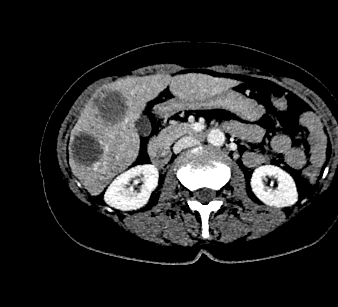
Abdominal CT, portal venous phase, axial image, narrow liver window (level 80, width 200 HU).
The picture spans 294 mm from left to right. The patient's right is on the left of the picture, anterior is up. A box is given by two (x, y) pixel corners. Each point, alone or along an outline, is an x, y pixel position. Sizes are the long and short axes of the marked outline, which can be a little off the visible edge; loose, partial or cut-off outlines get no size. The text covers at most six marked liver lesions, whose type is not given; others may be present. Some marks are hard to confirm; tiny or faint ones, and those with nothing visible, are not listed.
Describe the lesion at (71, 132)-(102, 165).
Rounded hypoattenuating lesion in the right liver lobe, about 30 by 28 mm. It measures about 35 HU against about 95 HU in the liver around it. It is well defined.
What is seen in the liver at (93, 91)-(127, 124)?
Round poorly enhancing, hypoattenuating mass lesion in the right liver lobe, toward the front, about 31 by 30 mm. It measures about 50 HU against about 100 HU in the liver around it.